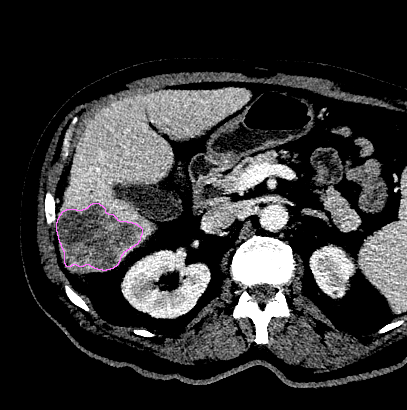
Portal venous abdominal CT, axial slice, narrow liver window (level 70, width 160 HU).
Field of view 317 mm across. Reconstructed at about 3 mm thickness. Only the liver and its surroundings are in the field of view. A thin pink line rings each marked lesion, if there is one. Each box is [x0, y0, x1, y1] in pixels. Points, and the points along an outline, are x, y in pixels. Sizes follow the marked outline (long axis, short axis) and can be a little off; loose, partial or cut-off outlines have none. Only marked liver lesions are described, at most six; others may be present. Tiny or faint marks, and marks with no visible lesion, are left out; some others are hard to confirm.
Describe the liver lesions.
There is a poorly enhancing, hypoattenuating lesion in the right liver lobe, measuring about 6.6 x 4.8 cm.
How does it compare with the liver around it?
It is hypoattenuating to the liver parenchyma by about 50 HU (45 versus 95 HU).